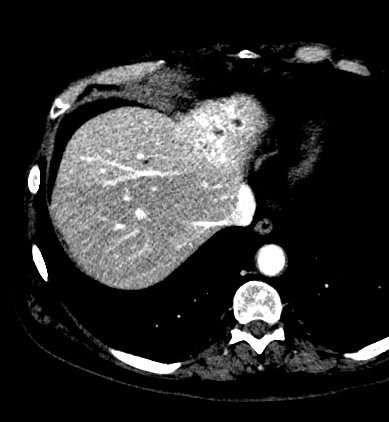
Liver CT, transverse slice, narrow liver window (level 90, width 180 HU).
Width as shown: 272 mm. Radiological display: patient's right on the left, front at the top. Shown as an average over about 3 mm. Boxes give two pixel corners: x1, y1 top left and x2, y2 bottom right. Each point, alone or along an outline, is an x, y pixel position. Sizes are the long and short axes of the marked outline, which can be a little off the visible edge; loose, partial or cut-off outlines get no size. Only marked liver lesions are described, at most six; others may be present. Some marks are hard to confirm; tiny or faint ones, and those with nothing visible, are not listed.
On this image: A hypoattenuating lesion is seen in the left lobe; it measures about 0.6 cm on this slice. It is too small to characterize. Its bounding box is x1=233 y1=119 x2=240 y2=125.
Summary: Hypoattenuating lesion in the left lobe, 6 mm on this slice.